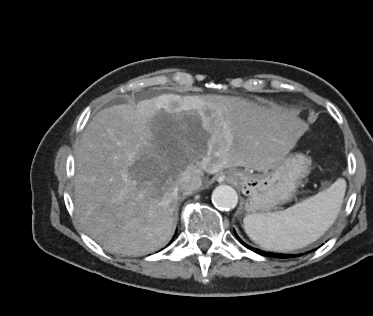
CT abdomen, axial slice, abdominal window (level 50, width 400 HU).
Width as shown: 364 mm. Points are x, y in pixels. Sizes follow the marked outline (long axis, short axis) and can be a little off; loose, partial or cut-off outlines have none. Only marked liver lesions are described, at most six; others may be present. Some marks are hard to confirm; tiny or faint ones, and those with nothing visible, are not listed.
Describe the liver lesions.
This slice shows a lobulated heterogeneous lesion in the liver, about 109 by 91 mm overall.
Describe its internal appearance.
Its attenuation is heterogeneous, from about 25 to 120 HU. It may consist of adjoining lesions.